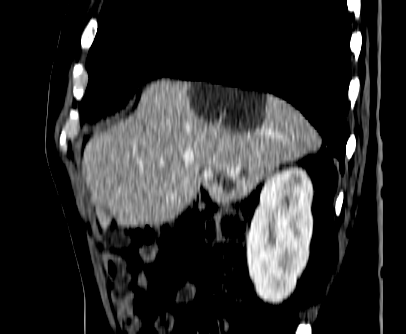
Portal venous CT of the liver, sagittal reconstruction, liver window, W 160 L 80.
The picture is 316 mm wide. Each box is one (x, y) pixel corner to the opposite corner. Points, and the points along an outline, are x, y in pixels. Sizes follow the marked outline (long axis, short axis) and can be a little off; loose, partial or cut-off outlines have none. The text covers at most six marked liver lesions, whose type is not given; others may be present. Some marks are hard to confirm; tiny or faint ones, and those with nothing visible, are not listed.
Findings: This plane shows three marked areas that join into one lesion outside it. (1a) Hypoattenuating part, 64 x 38 mm, in the right hepatic lobe, within (188, 84) to (265, 134). (1b) Poorly enhancing, hypoattenuating part, in the right lobe, at (229, 186). (1c) 6 x 4 mm hypoattenuating part in the right hepatic lobe, within (242, 170) to (246, 176). Part 1a's attenuation is about 30 HU; the adjacent liver is about 90 HU. Its margin is well defined.